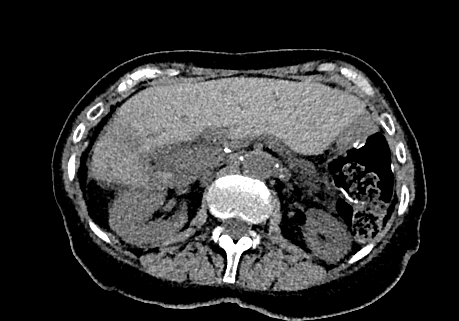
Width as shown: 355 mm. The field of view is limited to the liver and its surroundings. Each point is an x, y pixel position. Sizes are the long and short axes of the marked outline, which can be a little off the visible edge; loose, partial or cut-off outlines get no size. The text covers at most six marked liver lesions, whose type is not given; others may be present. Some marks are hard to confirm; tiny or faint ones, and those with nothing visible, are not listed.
CT of the liver, axial image, liver window.
On this image: There is a focal lesion in the right liver lobe. This slice passes near its lower end. Location on the image: (161, 155).
IMPRESSION: Focal lesion in the right liver lobe on this slice.